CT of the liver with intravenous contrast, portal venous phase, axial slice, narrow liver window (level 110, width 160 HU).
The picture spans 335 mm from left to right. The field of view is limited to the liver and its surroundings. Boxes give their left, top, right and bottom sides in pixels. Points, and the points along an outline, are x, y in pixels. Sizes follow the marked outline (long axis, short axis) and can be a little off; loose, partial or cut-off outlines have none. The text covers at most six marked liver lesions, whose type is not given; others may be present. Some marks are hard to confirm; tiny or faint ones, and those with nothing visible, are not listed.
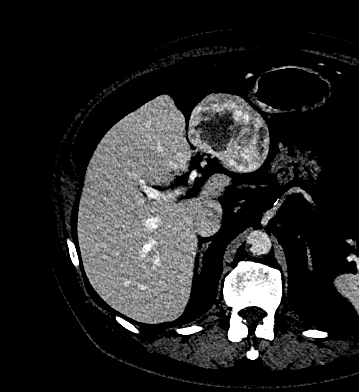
There is a large hypoattenuating lesion mainly in the left lobe, subcapsular. It is hypoattenuating to the liver parenchyma by about 35 HU (85 versus 120 HU). It enhances unevenly, from about 45 to 140 HU. Location on the image: (220, 130).